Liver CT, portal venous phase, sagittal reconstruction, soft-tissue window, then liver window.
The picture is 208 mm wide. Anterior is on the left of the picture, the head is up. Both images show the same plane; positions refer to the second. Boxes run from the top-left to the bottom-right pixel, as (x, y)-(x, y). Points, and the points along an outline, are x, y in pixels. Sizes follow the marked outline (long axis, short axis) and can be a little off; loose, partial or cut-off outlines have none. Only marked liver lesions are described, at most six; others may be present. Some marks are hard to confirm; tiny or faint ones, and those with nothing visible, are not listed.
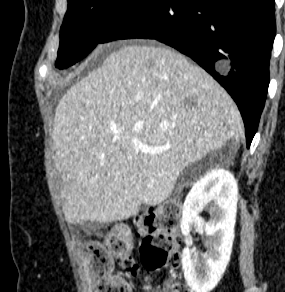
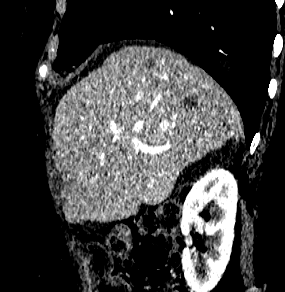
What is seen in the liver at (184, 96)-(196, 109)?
Hypoattenuating focal lesion in the right lobe, posteriorly, about 1.0 x 1.0 cm. It measures about 65 HU against about 115 HU in the liver around it.
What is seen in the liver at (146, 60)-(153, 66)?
Hypoattenuating focal lesion in the right hepatic lobe, about 0.6 cm. It is too small to characterize.